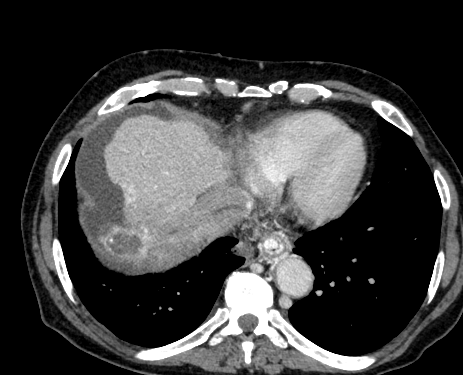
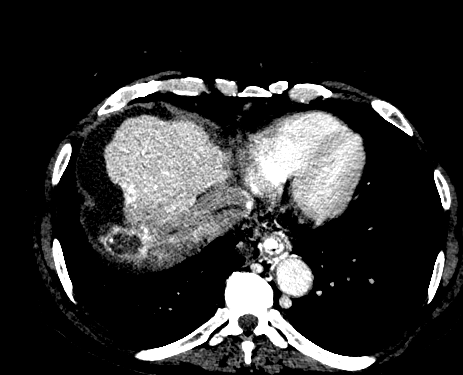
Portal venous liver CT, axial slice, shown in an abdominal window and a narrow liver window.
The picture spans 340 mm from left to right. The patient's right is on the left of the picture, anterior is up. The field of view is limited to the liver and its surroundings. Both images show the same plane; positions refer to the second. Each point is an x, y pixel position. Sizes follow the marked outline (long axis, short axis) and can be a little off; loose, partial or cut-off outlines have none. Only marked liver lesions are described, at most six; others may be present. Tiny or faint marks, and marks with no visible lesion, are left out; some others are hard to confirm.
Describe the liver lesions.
A large hypoattenuating lesion is seen mostly in the right hepatic lobe.
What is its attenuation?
It is hypoattenuating to the liver parenchyma by about 20 HU (90 versus 110 HU). It is partially enhancing, ranging from about 35 to 125 HU. It may consist of adjoining lesions.
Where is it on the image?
It lies at (216, 212).